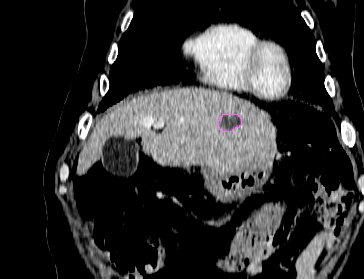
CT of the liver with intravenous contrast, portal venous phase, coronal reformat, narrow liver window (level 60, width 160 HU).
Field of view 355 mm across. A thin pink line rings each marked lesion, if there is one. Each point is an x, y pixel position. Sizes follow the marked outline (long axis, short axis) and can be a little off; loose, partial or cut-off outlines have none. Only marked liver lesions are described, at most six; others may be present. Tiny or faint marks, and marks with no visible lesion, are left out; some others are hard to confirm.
This plane shows an ovoid hypoattenuating, poorly enhancing lesion in the left liver lobe, about 22 x 16 mm. It measures about 35 HU against about 85 HU in the liver around it.